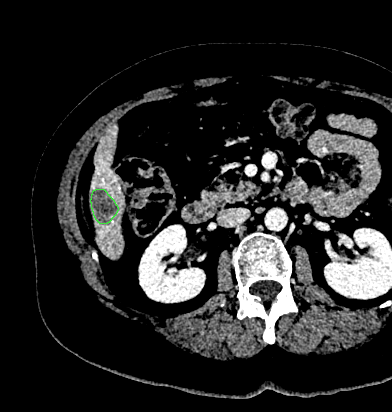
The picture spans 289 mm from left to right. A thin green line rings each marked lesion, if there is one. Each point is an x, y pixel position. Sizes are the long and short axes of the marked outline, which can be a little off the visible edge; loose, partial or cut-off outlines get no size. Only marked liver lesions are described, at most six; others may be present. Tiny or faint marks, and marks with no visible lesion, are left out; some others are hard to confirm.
CT of the liver, portal venous phase, axial slice, liver window.
There is a poorly enhancing, hypoattenuating lesion in the right hepatic lobe, abutting the liver capsule, measuring about 25 x 18 mm. It measures about 50 HU against about 100 HU in the liver around it.